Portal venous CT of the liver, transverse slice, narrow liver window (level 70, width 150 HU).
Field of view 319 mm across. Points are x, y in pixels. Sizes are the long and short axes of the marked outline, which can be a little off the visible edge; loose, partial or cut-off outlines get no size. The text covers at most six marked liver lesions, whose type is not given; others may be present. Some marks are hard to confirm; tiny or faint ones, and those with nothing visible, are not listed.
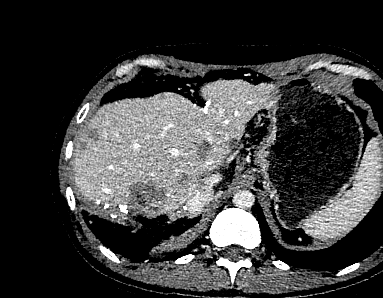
Description: Five marked liver lesions are seen on this slice. (1) Ovoid hypoattenuating mass, 36 x 27 mm, in the right lobe, toward the back, at (144, 197). (2) Hypoattenuating focal lesion, 15 x 12 mm, in the liver, at (204, 149). (3) Rounded hypoattenuating focal lesion, 11 x 9 mm, in the right hepatic lobe, at (92, 134). (4) 11 x 9 mm hypoattenuating lesion in the liver, at (183, 179). (5) 8 mm hypoattenuating lesion in the liver, at (233, 143). At this size, lesion 5 is too small to characterize. Lesion 1 measures about 60 HU against about 90 HU in the liver around it.
Conclusion: Five liver lesions, the largest 3.6 cm on this slice. All are hypoattenuating to the liver.